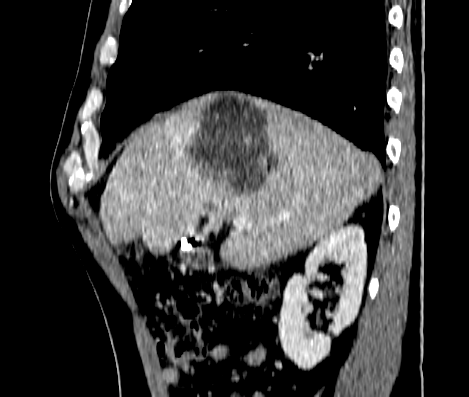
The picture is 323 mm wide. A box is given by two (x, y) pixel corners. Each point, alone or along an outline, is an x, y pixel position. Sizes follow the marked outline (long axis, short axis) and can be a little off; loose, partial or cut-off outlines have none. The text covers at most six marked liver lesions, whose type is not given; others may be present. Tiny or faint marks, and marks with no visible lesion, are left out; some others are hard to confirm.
Portal venous liver CT, sagittal reformat, liver window, W 180 L 60.
A hypoattenuating mass is seen mainly in the right lobe; it measures about 73 by 57 mm on this plane. Its attenuation is about 25 HU; the adjacent liver is about 85 HU. It lies within (187, 93)-(277, 193).